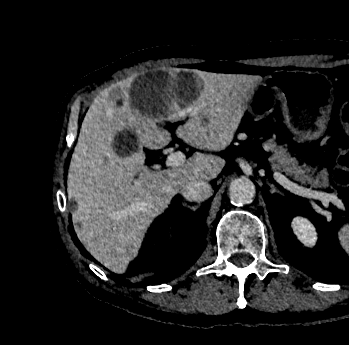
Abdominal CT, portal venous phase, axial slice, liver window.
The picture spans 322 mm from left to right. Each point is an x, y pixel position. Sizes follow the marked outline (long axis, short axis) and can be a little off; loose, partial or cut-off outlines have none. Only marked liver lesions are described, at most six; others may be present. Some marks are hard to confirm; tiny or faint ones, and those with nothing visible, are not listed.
This slice shows five marked liver lesions. (1) Lobulated hypoattenuating, poorly enhancing lesion, 88 x 52 mm overall, in the liver, at (154, 94). (2) Rounded hypoattenuating lesion, in the right liver lobe, at (126, 142). It is larger on the slices above. (3) Hypoattenuating focal lesion, 9 mm, in the right hepatic lobe, at (73, 204). (4) Hypoattenuating focal lesion, 7 mm, in the left liver lobe, at (205, 121). (5) Hypoattenuating lesion in the right hepatic lobe, toward the back, at (78, 224). At this size, lesion 4 is too small to characterize. Lesion 1 is hypoattenuating to the liver parenchyma by about 55 HU (45 versus 100 HU). Its outline is notched, as when neighboring lesions touch.